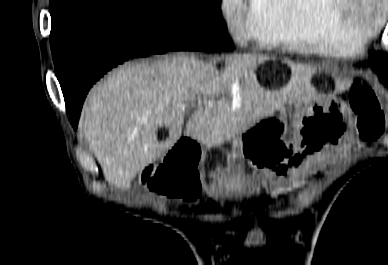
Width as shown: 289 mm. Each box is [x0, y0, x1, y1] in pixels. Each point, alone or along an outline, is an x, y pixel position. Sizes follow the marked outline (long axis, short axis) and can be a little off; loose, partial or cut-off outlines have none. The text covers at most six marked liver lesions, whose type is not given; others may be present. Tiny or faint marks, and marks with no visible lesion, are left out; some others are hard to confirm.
Liver CT, portal venous phase, coronal reconstruction, narrow liver window (level 90, width 200 HU).
Findings: Four marked liver lesions are seen on this plane. (1) Hypoattenuating lesion, 26 by 23 mm, in the left liver lobe, within [257, 60, 289, 89]. (2) Hypoattenuating lesion, 20 by 20 mm, in the left liver lobe, within [309, 70, 335, 96]. (3) Hypoattenuating lesion, 12 by 9 mm, in the liver, within [156, 127, 168, 140]. (4) Hypoattenuating lesion, 8 by 6 mm, in the left hepatic lobe, within [216, 60, 223, 69]. Lesion 1 is hypoattenuating to the liver parenchyma by about 90 HU (15 versus 105 HU). Its margin is well defined.
Conclusion: Multiple liver lesions, up to 2.6 cm here. All are hypoattenuating to the liver.